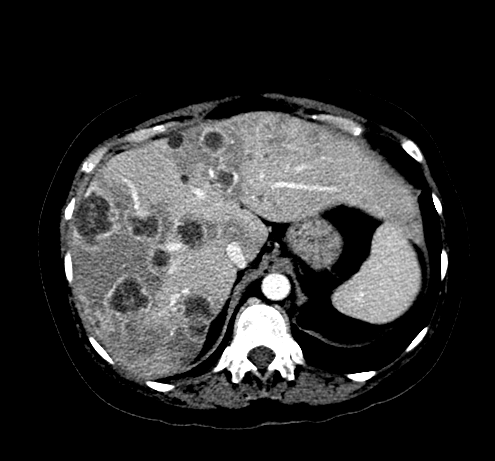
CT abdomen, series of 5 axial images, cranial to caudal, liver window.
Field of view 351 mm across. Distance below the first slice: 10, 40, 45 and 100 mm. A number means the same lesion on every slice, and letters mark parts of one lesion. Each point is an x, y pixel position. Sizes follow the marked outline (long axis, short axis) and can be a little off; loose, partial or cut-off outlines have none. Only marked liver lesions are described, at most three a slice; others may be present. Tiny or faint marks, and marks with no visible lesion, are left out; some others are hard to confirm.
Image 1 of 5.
There are at least eight marked areas on this slice; they are parts of at least five liver lesions. (1a) Large hypoattenuating part in the right lobe, at (129, 296). (1b) 3.7 x 3.2 cm round hypoattenuating part in the right lobe, at (93, 215). (2) Lobulated hypoattenuating lesion mostly in the right hepatic lobe, subcapsular, at (198, 313).
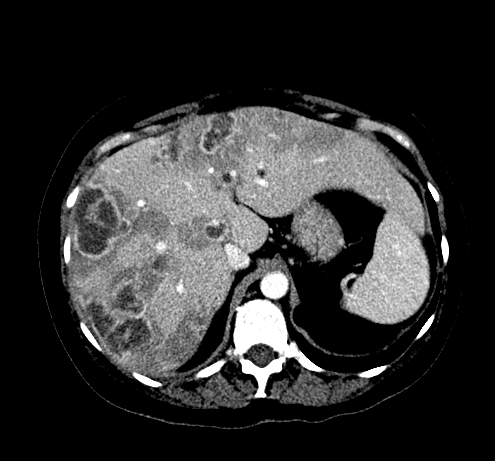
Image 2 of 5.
There are at least nine marked areas on this slice; they are parts of at least five liver lesions. (1a) Hypoattenuating part, 7.9 x 5.1 cm overall, in the right lobe, at (121, 330). (1b) Lobulated hypoattenuating part in the right hepatic lobe, 7.1 x 4.7 cm overall, at (97, 217). (1c) Ovoid hypoattenuating part, 3.3 x 2.3 cm, in the right hepatic lobe, at (200, 233). Part 1a's attenuation is about 50 HU; the adjacent liver is about 95 HU. It is heterogeneous, ranging from about 20 to 95 HU.
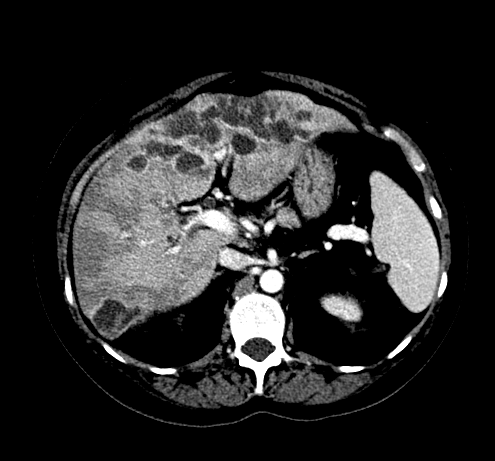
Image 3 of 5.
At least three marked liver lesions are seen on this slice. (3) Large hypoattenuating lesion, mainly in the left lobe, subcapsular, at (187, 139). (1) Large hypoattenuating lesion in the right lobe, abutting the liver capsule, at (114, 316). (4) Rounded hypoattenuating focal lesion, 1.9 x 1.6 cm, in the left hepatic lobe, at (243, 144). Lesion 3's attenuation is about 50 HU; the adjacent liver is about 95 HU. Its attenuation is heterogeneous, from about 20 to 115 HU.
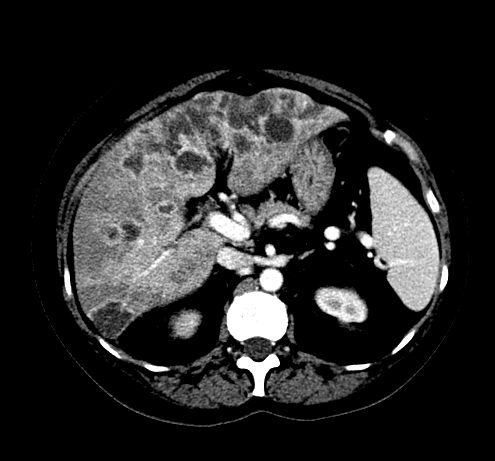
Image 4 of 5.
This slice shows at least seven marked areas, which belong to at least four liver lesions. (3) Large hypoattenuating mass lesion mostly in the left hepatic lobe, abutting the liver capsule, at (188, 135). (1a) Hypoattenuating part in the right liver lobe, toward the back, subcapsular, at (111, 319). (1b) Part, in the right liver lobe, at (126, 227). Lesion 3 measures about 55 HU against about 95 HU in the liver around it. It is heterogeneous, ranging from about 20 to 110 HU.
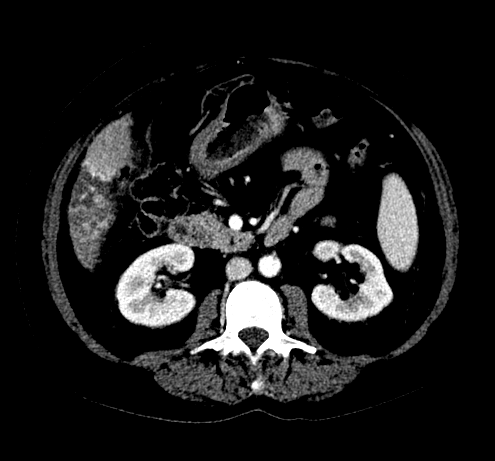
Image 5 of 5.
(1) Mass lesion in the right liver lobe, subcapsular. It is larger on the slices above. Its attenuation is heterogeneous, from about 25 to 95 HU. It lies at (91, 194).
IMPRESSION: The scan holds more than 15 marked liver lesions in both lobes.